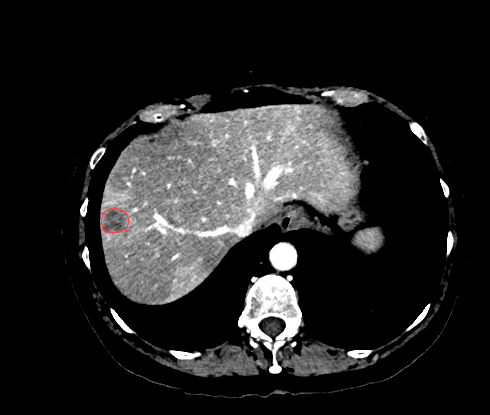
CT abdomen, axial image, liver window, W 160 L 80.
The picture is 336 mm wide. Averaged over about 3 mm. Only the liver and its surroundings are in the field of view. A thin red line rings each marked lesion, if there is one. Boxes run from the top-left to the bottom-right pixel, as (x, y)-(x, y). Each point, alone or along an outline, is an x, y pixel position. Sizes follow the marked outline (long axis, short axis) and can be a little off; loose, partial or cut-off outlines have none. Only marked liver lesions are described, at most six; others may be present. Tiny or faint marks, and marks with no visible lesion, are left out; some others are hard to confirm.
{"findings": "This slice shows a rounded hypoattenuating lesion in the right lobe, subcapsular, about 18 by 16 mm.", "appearance": "It measures about 65 HU against about 100 HU in the liver around it.", "impression": "Rounded hypoattenuating lesion, 1.8 cm, in the right lobe."}